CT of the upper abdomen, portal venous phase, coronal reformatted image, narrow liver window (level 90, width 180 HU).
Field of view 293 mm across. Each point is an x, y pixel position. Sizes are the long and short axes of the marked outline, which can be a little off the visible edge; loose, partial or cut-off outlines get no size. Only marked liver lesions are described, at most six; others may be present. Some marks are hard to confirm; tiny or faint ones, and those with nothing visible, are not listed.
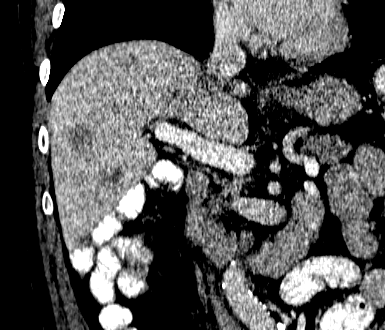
On this image: Three marked liver lesions are seen on this plane. (1) Hypoattenuating lesion, in the right hepatic lobe, at (81, 136). This plane passes near its edge. (2) 16 by 16 mm rounded hypoattenuating lesion in the right lobe, at (113, 177). (3) Hypoattenuating lesion, in the right liver lobe, at (172, 93). Lesion 1 is hypoattenuating to the liver parenchyma by about 35 HU (75 versus 110 HU).
Conclusion: Multiple liver lesions in the right lobe. All are hypoattenuating to the liver.